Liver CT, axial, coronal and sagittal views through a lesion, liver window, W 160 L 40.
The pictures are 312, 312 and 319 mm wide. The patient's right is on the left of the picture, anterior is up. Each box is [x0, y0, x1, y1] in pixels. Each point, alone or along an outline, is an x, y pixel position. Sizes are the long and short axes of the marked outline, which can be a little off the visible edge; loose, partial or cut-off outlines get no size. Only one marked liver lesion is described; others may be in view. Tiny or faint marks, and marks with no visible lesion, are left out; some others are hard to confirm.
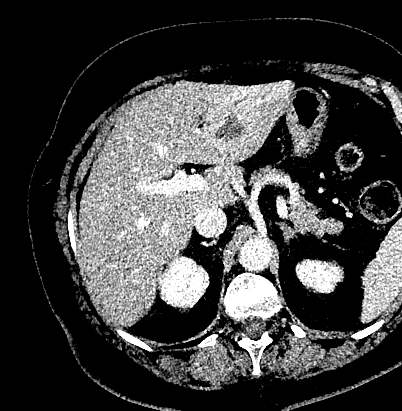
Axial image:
Hypoattenuating focal lesion in the left lobe, about 2.3 x 1.9 cm. Its attenuation is about 35 HU; the adjacent liver is about 80 HU. Outline: 228,115 233,115 236,117 243,126 243,131 234,138 224,140 217,137 215,132 218,122 223,117.
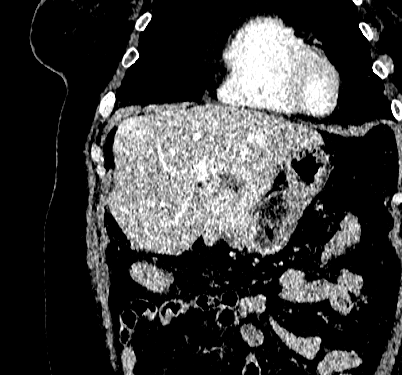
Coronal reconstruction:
2.3 x 2.0 cm. Its edge follows 225,173 233,174 243,182 242,194 238,198 235,198 234,196 217,194 217,179 219,175.
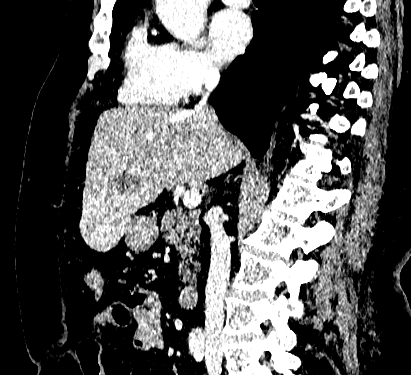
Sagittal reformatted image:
2.1 x 1.8 cm. Its outline runs through 124,172 135,175 139,181 138,189 134,194 129,196 119,194 114,182 115,177 118,174.
Summary: The lesion spans 22 mm transverse, 21 mm anteroposterior and 21 mm craniocaudal, volume about 4.7 mL.